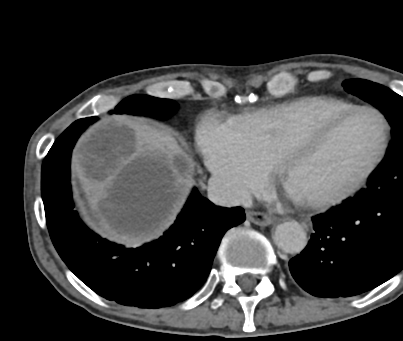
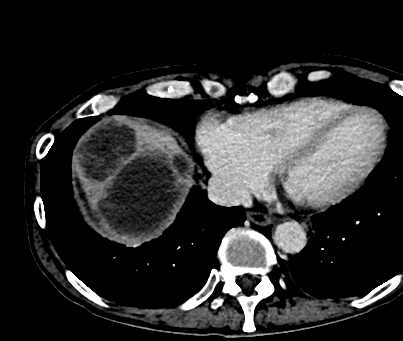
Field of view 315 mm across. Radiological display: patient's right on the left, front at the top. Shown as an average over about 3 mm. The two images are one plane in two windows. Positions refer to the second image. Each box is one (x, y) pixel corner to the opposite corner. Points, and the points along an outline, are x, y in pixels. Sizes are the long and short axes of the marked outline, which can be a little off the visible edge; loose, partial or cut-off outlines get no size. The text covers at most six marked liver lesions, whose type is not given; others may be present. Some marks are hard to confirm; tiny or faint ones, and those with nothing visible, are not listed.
CT abdomen with intravenous contrast, portal venous phase, axial image, shown in an abdominal window and a narrow liver window.
FINDINGS: Hypoattenuating mass lesion mostly in the right hepatic lobe, subcapsular, about 97 by 82 mm overall. It measures about 30 HU against about 75 HU in the liver around it. It may consist of adjoining lesions. Its outline runs through 110,120 133,130 137,154 153,150 170,157 183,154 190,163 191,173 184,180 184,193 179,204 167,222 147,237 119,234 98,219 96,207 105,196 110,181 88,178 77,159 76,150 81,140 96,126.
IMPRESSION: Hypoattenuating mass lesion, 9.7 cm, mostly in the right hepatic lobe.